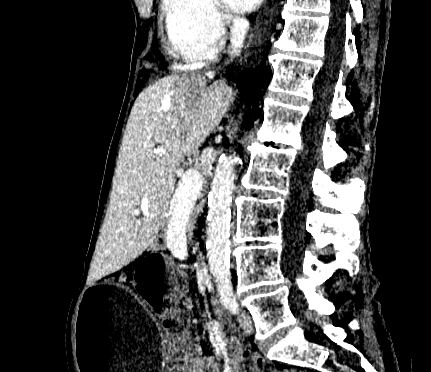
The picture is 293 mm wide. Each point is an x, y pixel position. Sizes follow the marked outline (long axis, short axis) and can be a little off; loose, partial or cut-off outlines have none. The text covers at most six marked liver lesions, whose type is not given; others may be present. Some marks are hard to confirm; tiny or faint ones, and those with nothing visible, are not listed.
CT abdomen with intravenous contrast, portal venous phase, sagittal reformat, liver window, W 150 L 80.
A faintly hypoattenuating lesion is seen in the liver. Its attenuation is about 95 HU; the adjacent liver is about 110 HU. Position: (187, 95).